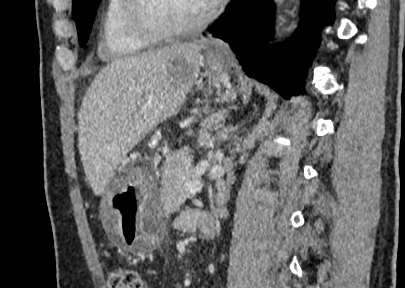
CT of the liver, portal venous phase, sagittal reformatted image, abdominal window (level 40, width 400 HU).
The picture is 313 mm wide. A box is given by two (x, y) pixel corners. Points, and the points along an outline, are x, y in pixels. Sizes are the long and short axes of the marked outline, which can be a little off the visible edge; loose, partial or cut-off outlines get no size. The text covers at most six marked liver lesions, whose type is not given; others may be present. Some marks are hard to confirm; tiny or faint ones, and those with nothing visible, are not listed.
- Findings: A hypoattenuating, poorly enhancing lesion is seen in the left liver lobe; it measures about 26 x 22 mm on this plane.
- Appearance: It measures about 45 HU against about 85 HU in the liver around it.
- Position: It lies within (167, 54)-(194, 87).
- Impression: Hypoattenuating, poorly enhancing lesion, 2.6 cm, in the left liver lobe.